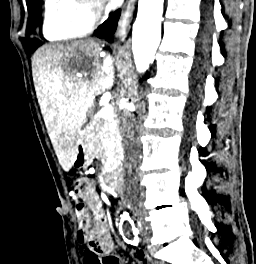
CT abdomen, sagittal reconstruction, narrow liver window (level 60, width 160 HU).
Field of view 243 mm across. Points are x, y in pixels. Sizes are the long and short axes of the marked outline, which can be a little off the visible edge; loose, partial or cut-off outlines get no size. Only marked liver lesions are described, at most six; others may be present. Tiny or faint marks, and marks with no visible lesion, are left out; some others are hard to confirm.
Description: A rounded hypoattenuating lesion is seen mostly in the left hepatic lobe; it measures about 38 by 37 mm on this plane. Its attenuation is about 65 HU; the adjacent liver is about 95 HU.
IMPRESSION: Rounded hypoattenuating lesion mostly in the left hepatic lobe, 3.8 cm on this plane.